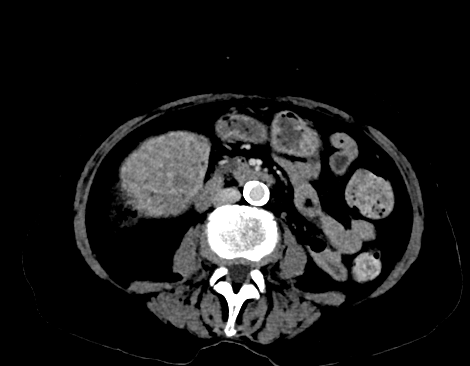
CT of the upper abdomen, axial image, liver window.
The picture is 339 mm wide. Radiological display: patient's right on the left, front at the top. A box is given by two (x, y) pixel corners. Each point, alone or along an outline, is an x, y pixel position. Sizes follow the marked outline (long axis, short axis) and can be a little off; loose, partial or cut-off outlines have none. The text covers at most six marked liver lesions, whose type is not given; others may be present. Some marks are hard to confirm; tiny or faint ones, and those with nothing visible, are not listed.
On this image: Mass mainly in the right lobe, about 6.4 x 5.3 cm. Position: (126, 130)-(205, 214).
Conclusion: Mass mainly in the right lobe, up to 6.4 cm here.